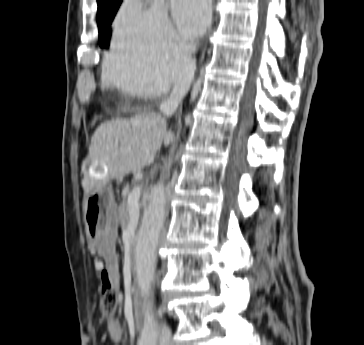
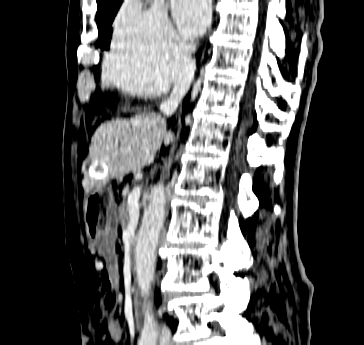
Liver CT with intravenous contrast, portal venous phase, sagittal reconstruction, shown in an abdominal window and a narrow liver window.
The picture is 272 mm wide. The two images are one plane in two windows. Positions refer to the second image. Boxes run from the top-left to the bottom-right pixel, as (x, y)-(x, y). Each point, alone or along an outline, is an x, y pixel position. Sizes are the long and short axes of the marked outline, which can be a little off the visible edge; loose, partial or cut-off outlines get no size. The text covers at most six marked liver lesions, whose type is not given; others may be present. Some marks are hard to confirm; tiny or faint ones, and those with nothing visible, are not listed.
- Findings: There is a hyperattenuating lesion in the left hepatic lobe, measuring about 19 x 16 mm.
- Appearance: It measures about 145 HU against about 105 HU in the liver around it.
- Position: Its edge follows (94, 160) (102, 160) (102, 162) (105, 163) (106, 175) (104, 175) (103, 178) (87, 178) (87, 172) (84, 170) (84, 163) (93, 163).
- Impression: Hyperattenuating lesion in the left hepatic lobe, up to 1.9 cm here.